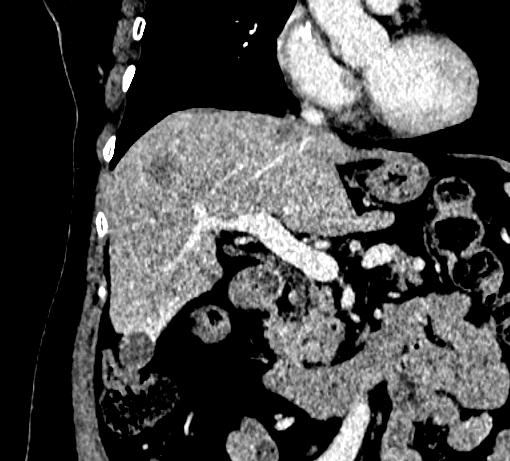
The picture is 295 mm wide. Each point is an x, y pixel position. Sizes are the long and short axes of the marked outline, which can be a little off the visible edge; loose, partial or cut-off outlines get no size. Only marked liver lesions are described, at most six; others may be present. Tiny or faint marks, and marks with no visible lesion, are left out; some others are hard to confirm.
Abdominal CT, portal venous phase, coronal reformatted image, narrow liver window (level 60, width 150 HU).
{"findings": "Three focal liver lesions are marked on this plane. (1) Round hypoattenuating lesion, 2.2 x 2.2 cm, in the right liver lobe, at (162, 168). (2) 2.1 x 1.8 cm poorly enhancing, hypoattenuating lesion in the right liver lobe, at (137, 347). (3) Hypoattenuating focal lesion, 1.7 x 1.4 cm, in the liver, at (290, 132).", "appearance": "Lesion 1 is hypoattenuating to the liver parenchyma by about 20 HU (55 versus 75 HU).", "impression": "Multiple liver lesions, up to 2.2 cm here. All are hypoattenuating to the liver."}